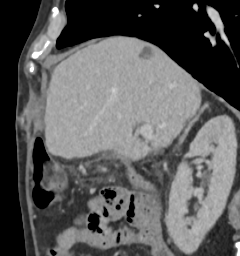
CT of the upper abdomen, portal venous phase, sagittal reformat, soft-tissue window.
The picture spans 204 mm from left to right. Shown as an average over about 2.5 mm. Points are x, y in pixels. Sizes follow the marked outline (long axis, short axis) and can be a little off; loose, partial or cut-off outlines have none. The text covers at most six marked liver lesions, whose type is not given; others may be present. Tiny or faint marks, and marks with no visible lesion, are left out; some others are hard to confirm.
Findings: A round hypoattenuating lesion is seen in the liver; it measures about 1.3 x 1.1 cm on this plane. It measures about 25 HU against about 95 HU in the liver around it. It is well circumscribed. It lies at (146, 53).
Conclusion: Round hypoattenuating lesion, 1.3 cm, in the liver.